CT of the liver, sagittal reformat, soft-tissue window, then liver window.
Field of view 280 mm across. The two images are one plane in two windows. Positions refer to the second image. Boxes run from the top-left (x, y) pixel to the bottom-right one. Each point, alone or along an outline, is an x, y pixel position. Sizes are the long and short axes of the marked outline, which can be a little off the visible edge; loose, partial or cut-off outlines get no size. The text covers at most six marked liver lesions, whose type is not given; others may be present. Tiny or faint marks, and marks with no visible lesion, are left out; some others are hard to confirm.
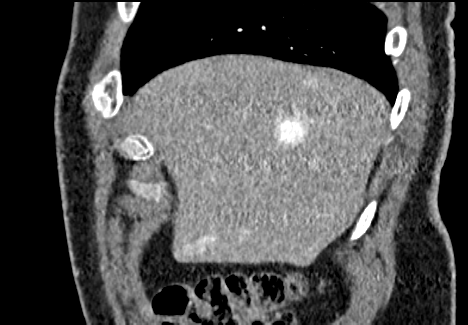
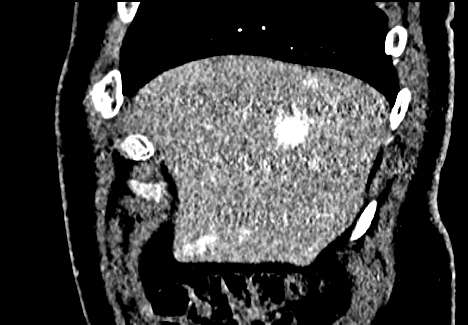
On this image: Two focal liver lesions are marked on this plane. (1) 22 x 18 mm markedly hyperattenuating focal lesion in the right lobe, outline 291,115 304,115 306,129 303,132 301,140 296,140 295,143 281,143 281,131 279,130 277,121 280,120 281,117 290,117. (2) Hyperattenuating lesion, in the right liver lobe, at (206, 242).
Conclusion: Multiple liver lesions in the right lobe.